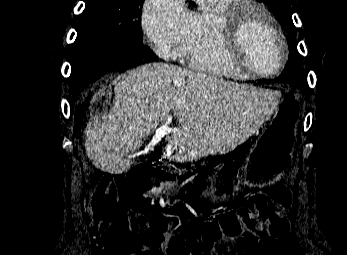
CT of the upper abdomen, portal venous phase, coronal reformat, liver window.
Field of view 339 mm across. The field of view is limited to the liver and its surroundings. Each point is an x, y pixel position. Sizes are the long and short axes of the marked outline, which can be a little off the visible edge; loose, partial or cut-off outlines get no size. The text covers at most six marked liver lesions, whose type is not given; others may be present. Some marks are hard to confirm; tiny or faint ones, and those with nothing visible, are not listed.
Findings: This plane shows an oval hypoattenuating focal lesion in the right lobe, about 25 x 18 mm. It measures about 65 HU against about 110 HU in the liver around it.
Conclusion: Oval hypoattenuating focal lesion in the right lobe, 2.5 cm on this plane.